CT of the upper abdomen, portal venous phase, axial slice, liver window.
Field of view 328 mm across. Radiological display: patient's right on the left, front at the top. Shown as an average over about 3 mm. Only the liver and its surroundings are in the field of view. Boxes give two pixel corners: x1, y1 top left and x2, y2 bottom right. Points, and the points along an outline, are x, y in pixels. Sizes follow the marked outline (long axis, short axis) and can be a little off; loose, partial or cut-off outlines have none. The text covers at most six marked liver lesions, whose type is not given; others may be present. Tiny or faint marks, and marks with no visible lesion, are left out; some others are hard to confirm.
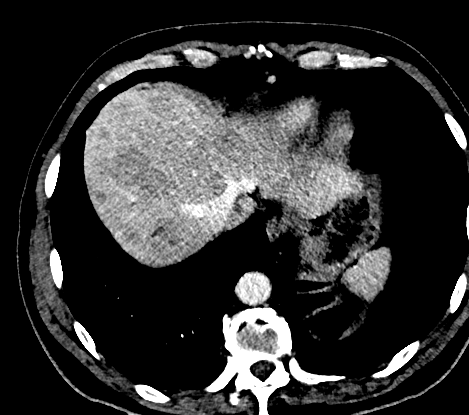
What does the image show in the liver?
At least four marked liver lesions are seen on this slice. (1) Oval mildly hypoattenuating mass, 48 x 28 mm, mainly in the right lobe, outline 126,146 132,146 141,152 148,159 150,164 163,175 166,184 165,191 163,193 155,197 149,197 135,187 126,186 119,183 102,170 102,165 108,161 119,149. (2) 24 x 20 mm rounded hypoattenuating focal lesion mainly in the right lobe, outline 163,219 177,220 181,225 182,236 181,239 175,244 165,245 162,247 156,245 153,242 151,234 158,222. (3) 9 x 7 mm hypoattenuating focal lesion in the right hepatic lobe, outline 97,192 101,192 105,195 105,199 103,201 97,201 95,199 94,195. (4) 5 mm hypoattenuating focal lesion in the left lobe, within x1=222 y1=138 x2=228 y2=144. Lesions 3 and 4 are too small to characterize.
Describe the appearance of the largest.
Lesion 1's attenuation is about 90 HU; the adjacent liver is about 105 HU.